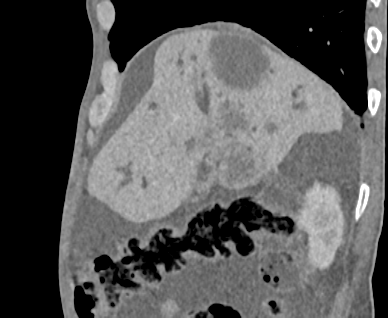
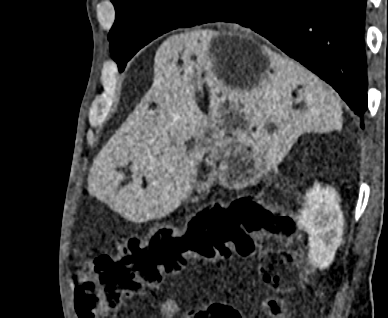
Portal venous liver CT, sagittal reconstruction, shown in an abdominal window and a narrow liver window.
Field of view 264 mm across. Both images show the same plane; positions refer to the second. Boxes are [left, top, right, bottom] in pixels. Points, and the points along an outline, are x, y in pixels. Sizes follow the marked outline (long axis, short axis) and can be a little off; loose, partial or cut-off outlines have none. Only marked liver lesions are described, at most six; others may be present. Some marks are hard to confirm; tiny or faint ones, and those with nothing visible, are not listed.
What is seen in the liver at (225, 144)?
Lobulated hypoattenuating lesion in the right liver lobe. It measures about 60 HU against about 90 HU in the liver around it. It enhances only in part, measuring from about 35 to 90 HU. Its outline is notched, as when neighboring lesions touch.
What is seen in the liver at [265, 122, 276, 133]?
Hypoattenuating focal lesion in the right hepatic lobe, posteriorly, about 9 mm.
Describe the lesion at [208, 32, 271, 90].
Hypoattenuating mass in the right lobe, about 46 x 38 mm. Its attenuation is about 30 HU; the adjacent liver is about 95 HU.